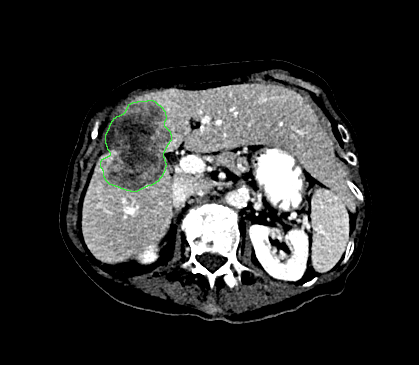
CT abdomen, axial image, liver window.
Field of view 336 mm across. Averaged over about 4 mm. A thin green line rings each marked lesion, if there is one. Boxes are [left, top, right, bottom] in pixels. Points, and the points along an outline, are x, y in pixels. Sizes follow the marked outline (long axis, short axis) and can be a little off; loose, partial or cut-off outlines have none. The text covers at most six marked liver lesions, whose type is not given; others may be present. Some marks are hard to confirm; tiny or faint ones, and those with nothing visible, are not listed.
A hypoattenuating lesion is seen mainly in the right lobe; it measures about 7.4 x 5.4 cm on this slice. Its attenuation is about 75 HU; the adjacent liver is about 135 HU. Its attenuation is heterogeneous, from about 35 to 115 HU.